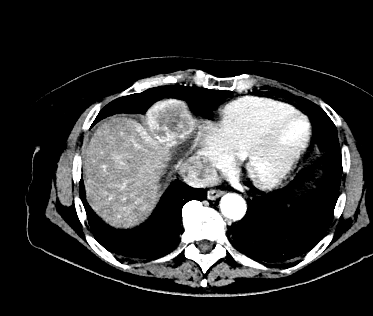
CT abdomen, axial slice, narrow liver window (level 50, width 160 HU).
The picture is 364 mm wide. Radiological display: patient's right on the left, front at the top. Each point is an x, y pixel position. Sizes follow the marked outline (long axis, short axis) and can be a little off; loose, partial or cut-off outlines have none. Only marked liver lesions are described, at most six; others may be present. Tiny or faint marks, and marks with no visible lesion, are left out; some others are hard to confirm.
A slightly hypoattenuating mass lesion is seen in the liver. This slice passes near its upper end. It is hypoattenuating to the liver parenchyma by about 10 HU (65 versus 75 HU). Position: (172, 120).